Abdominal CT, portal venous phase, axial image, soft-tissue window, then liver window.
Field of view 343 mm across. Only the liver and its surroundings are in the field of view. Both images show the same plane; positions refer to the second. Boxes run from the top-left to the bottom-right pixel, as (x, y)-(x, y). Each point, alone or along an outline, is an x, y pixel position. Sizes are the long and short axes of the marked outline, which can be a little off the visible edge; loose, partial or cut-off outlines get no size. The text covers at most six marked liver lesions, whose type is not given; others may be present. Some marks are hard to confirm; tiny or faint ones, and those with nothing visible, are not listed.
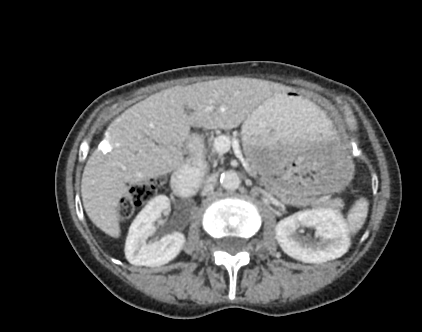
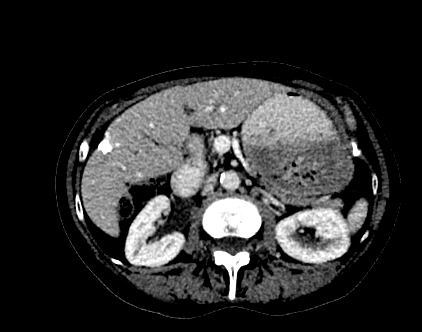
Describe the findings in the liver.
Markedly hyperattenuating lesion in the right lobe, subcapsular.
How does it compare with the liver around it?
It contains markedly hyperattenuating material (over 500 HU) at (104, 146).
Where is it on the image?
It lies at (104, 148).